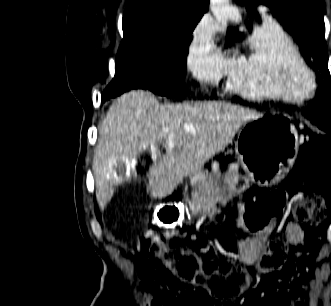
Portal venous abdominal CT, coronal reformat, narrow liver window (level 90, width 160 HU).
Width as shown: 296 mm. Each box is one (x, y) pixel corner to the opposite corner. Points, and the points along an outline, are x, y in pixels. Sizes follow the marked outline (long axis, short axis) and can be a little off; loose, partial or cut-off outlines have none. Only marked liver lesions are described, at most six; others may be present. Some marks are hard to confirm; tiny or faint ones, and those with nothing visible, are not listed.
FINDINGS: There is an oval hypoattenuating focal lesion in the right hepatic lobe, measuring about 18 x 13 mm. Its attenuation is about 80 HU; the adjacent liver is about 110 HU. Its edge follows 117,161 122,161 126,165 127,173 125,178 123,178 122,180 115,178 113,173 113,165.
Conclusion: Oval hypoattenuating focal lesion, 1.8 cm, in the right hepatic lobe.